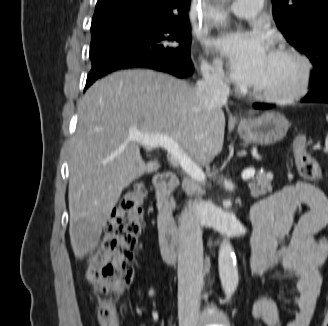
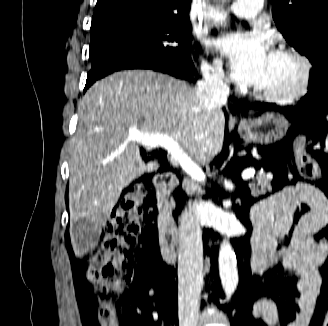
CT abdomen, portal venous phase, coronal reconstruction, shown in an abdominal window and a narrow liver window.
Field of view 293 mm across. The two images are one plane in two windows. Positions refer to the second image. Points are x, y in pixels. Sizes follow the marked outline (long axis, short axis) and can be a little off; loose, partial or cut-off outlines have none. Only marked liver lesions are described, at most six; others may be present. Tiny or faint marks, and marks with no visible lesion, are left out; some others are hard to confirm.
Hypoattenuating lesion in the right hepatic lobe, subcapsular. It is hypoattenuating to the liver parenchyma by about 20 HU (50 versus 70 HU). Position: (84, 231).